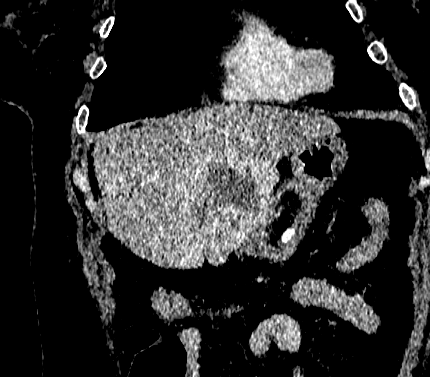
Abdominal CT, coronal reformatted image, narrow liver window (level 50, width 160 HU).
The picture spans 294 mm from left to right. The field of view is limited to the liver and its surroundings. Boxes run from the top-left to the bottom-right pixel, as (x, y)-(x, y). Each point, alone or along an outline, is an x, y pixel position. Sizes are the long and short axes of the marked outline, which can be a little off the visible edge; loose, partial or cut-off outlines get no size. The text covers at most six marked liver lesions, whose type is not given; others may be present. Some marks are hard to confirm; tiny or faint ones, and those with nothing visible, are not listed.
Findings: This plane shows a hypoattenuating lesion in the left hepatic lobe. It is hypoattenuating to the liver parenchyma by about 35 HU (40 versus 75 HU). Its attenuation is heterogeneous, from about 10 to 90 HU. It lies at (227, 196).
Impression: Hypoattenuating lesion in the left hepatic lobe.